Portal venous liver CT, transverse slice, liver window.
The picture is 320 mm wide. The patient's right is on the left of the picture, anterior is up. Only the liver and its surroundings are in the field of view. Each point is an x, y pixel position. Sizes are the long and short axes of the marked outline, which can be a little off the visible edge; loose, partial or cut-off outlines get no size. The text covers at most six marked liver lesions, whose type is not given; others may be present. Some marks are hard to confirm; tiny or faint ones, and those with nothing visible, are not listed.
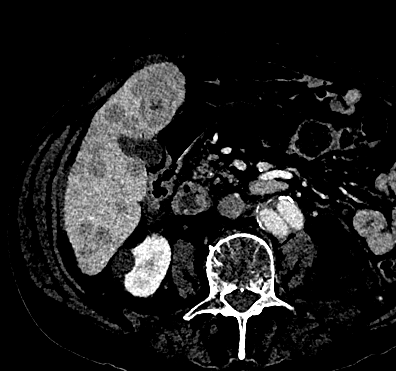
One marked liver lesion appears as six separate parts on this slice. (1a) Large hypoattenuating part, in the liver, subcapsular, at (153, 99). This slice passes near its lower end. (1b) Part with heterogeneous enhancement, in the right liver lobe, at (99, 159). This slice passes near its lower end. (1c) Lobulated hypoattenuating part in the right liver lobe, subcapsular, at (92, 238). It is larger on the slices above. (1d) Round hypoattenuating part in the right hepatic lobe, at (134, 166). It is larger on the slices above. (1e) Slightly hypoattenuating part in the right lobe, at (122, 192). It is larger on the slices above. (1f) Hypoattenuating part in the right hepatic lobe, at (122, 207). This slice passes near its lower end. Part 1a measures about 75 HU against about 100 HU in the liver around it.